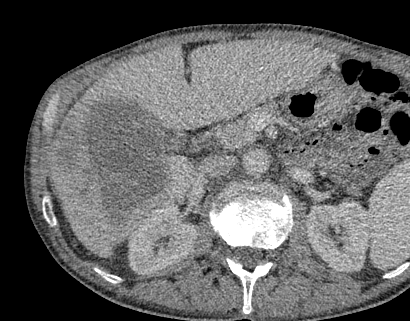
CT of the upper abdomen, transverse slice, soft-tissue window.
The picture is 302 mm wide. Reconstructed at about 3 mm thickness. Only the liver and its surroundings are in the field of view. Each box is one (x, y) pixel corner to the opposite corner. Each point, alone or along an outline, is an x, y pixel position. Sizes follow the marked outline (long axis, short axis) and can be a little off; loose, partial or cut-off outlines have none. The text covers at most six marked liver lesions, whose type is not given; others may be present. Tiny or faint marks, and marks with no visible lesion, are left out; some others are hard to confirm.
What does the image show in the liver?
This slice shows a hypoattenuating mass lesion in the right hepatic lobe, about 98 x 82 mm.
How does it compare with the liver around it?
Its attenuation is about 35 HU; the adjacent liver is about 80 HU.
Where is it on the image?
Its edge follows 106,98 136,102 157,119 168,139 168,183 164,191 138,209 122,229 116,229 107,222 94,189 84,195 81,193 86,182 82,168 64,167 59,163 58,155 65,128 78,129 88,107.